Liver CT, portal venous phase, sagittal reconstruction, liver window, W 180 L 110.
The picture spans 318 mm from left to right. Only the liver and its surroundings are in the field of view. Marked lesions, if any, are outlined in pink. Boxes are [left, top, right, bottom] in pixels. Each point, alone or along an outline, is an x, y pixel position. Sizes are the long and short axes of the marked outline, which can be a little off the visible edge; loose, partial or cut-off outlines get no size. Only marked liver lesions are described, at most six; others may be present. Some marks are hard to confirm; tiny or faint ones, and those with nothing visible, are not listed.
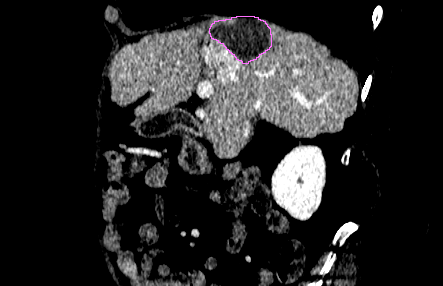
There is an ovoid hypoattenuating, poorly enhancing lesion in the right lobe, subcapsular, measuring about 4.5 x 3.3 cm. It measures about 50 HU against about 115 HU in the liver around it. Its margin is well defined.